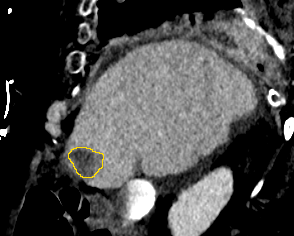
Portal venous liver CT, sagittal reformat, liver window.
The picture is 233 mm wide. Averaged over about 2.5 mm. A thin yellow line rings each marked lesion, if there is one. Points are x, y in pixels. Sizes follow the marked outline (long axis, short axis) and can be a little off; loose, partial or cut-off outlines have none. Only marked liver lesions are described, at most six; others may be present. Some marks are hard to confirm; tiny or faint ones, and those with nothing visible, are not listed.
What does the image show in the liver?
There is a hypoattenuating, poorly enhancing lesion in the right lobe, measuring about 27 x 22 mm.
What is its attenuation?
Its attenuation is about 45 HU; the adjacent liver is about 100 HU.